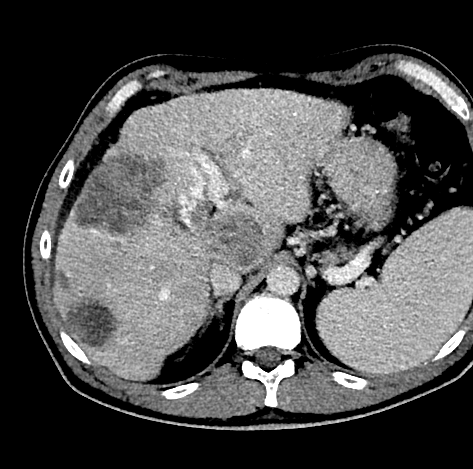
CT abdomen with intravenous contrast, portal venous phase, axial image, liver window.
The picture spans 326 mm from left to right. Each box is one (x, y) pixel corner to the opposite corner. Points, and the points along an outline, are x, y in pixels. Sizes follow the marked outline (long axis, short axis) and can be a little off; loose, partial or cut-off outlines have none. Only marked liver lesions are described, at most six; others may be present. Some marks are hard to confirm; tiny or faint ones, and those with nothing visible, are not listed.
Description: There are four marked areas on this slice; they are parts of three liver lesions. (1a) Poorly enhancing, hypoattenuating part, 73 x 51 mm, mostly in the right hepatic lobe, within (75, 152) to (164, 234). (1b) Lobulated hypoattenuating part in the liver, 56 x 37 mm overall, within (192, 207) to (267, 267). (2) Hypoattenuating lesion, 37 x 30 mm, in the right liver lobe, within (66, 299) to (115, 347). (3) 9 x 7 mm hypoattenuating lesion in the right lobe, within (59, 275) to (68, 287). Lesion 3 is too small to characterize. Part 1a is hypoattenuating to the liver parenchyma by about 35 HU (50 versus 85 HU).
Impression: Multiple liver lesions, up to 7.3 cm here. All are hypoattenuating to the liver.